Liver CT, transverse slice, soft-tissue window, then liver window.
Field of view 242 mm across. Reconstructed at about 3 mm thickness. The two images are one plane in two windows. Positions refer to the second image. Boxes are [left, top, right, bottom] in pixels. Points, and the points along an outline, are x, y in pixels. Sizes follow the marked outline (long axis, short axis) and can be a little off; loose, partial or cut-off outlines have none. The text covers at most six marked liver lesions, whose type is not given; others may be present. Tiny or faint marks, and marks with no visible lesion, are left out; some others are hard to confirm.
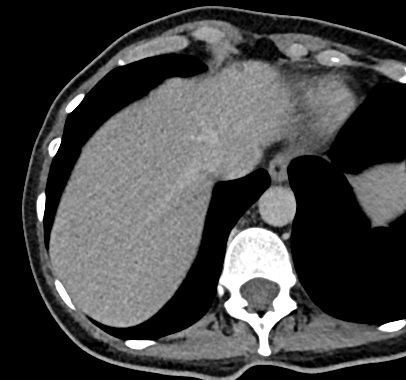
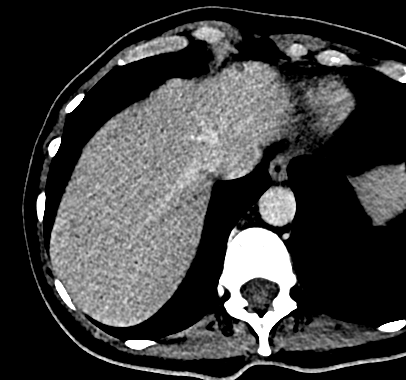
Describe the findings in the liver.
A hypoattenuating focal lesion is seen in the left lobe, subcapsular; it measures about 0.7 cm on this slice. At this size it is too small to characterize.
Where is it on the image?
Its edge follows 236,63 243,63 245,69 242,72 239,71 235,68.